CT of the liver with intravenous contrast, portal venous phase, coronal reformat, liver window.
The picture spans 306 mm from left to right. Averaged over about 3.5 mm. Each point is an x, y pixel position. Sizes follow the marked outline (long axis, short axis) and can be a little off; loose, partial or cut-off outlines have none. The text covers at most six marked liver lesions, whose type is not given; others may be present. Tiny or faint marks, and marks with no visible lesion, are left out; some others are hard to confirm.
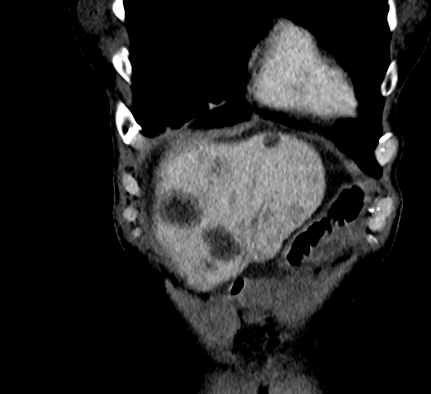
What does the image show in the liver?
This plane shows at least four marked areas, which belong to at least three liver lesions. (1a) Round hypoattenuating, poorly enhancing part, 35 by 31 mm, in the liver, at (177, 207). (1b) 32 by 24 mm oval poorly enhancing, hypoattenuating part mostly in the left hepatic lobe, at (223, 246). (2) Hypoattenuating lesion, 13 by 13 mm, in the left lobe, at (217, 165). (3) Round poorly enhancing, hypoattenuating lesion, 12 by 11 mm, in the left hepatic lobe, at (272, 140).
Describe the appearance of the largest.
Part 1a's attenuation is about 45 HU; the adjacent liver is about 90 HU.